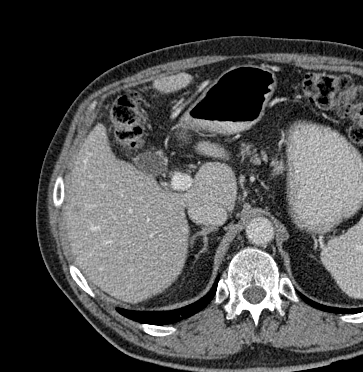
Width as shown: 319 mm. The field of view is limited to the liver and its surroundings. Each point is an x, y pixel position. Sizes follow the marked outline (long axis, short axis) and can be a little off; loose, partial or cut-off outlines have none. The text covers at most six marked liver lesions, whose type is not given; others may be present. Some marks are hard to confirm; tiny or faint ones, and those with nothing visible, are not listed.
Abdominal CT, portal venous phase, axial slice, soft-tissue window, W 400 L 50.
A hypoattenuating lesion is seen in the right liver lobe; it measures about 5 mm on this slice. At this size it is too small to characterize. Location on the image: (76, 209).